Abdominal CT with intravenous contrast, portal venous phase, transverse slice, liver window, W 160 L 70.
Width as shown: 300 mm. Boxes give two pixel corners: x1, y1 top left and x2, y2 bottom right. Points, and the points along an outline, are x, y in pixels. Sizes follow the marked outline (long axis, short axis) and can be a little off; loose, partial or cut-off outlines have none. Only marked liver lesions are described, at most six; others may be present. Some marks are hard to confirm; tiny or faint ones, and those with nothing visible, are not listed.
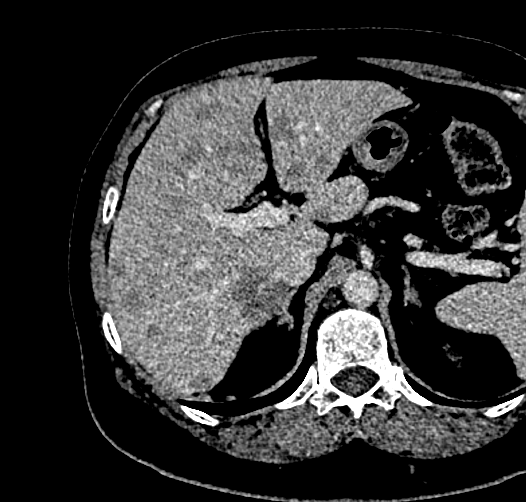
On this image: This slice shows at least six marked liver lesions. (1) Rounded hypoattenuating mass, 3.3 x 3.1 cm, in the right lobe, within x1=231 y1=268 x2=288 y2=321. (2) Hypoattenuating lesion, 1.5 x 1.2 cm, in the right liver lobe, within x1=121 y1=287 x2=144 y2=310. (3) Hypoattenuating lesion, 1.4 x 1.2 cm, in the left liver lobe, within x1=272 y1=116 x2=291 y2=137. (4) Hypoattenuating lesion, in the right liver lobe, at (192, 154). (5) 0.9 x 0.7 cm hypoattenuating lesion in the liver, within x1=287 y1=166 x2=301 y2=178. (6) 0.6 cm hypoattenuating focal lesion in the right hepatic lobe, within x1=148 y1=326 x2=157 y2=335. Lesions 5 and 6 are too small to characterize. Lesion 1 is hypoattenuating to the liver parenchyma by about 30 HU (55 versus 85 HU).
Impression: Multiple liver lesions in both lobes, up to 3.3 cm here. All are hypoattenuating to the liver.